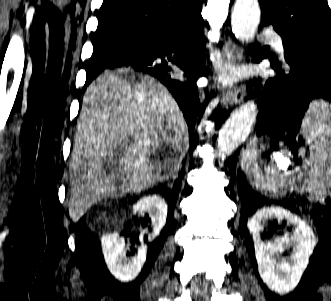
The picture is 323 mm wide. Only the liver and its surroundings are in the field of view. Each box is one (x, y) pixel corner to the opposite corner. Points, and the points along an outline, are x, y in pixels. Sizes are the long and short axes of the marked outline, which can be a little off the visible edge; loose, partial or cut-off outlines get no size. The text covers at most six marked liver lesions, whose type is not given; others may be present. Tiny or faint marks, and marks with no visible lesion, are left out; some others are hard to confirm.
CT abdomen with intravenous contrast, portal venous phase, coronal reconstruction, liver window.
{"findings": "There are three marked areas on this plane; they are parts of two liver lesions. (1a) Hypoattenuating part, mainly in the right lobe, at (167, 149). (1b) Poorly enhancing, hypoattenuating part in the right hepatic lobe, at (111, 165). (2) Hypoattenuating, poorly enhancing focal lesion in the right liver lobe, subcapsular, at (131, 76).", "appearance": "Part 1a measures about 45 HU against about 85 HU in the liver around it. It is partially enhancing, ranging from about 15 to 80 HU.", "impression": "Multiple liver lesions in the right lobe. All are hypoattenuating to the liver."}